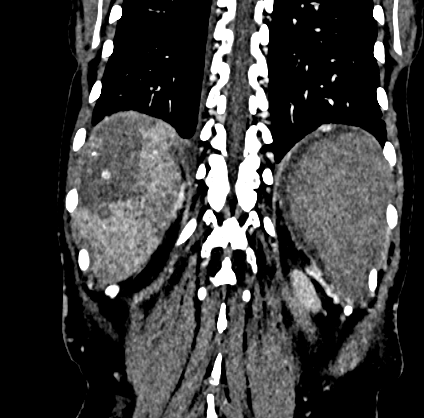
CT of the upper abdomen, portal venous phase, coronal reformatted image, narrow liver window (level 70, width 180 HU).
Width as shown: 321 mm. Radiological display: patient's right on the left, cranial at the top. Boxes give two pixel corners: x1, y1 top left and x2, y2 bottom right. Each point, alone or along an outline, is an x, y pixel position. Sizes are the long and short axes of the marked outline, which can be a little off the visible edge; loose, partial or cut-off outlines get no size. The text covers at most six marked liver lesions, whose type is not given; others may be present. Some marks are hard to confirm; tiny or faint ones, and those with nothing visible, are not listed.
This plane shows at least two marked areas that join into one lesion outside it. (1a) Large poorly enhancing, hypoattenuating part in the right lobe, at (120, 141). (1b) Hypoattenuating part, in the right liver lobe, at (162, 203). Part 1a is hypoattenuating to the liver parenchyma by about 35 HU (50 versus 85 HU). It could be a cluster of lesions or two adjacent lesions that have merged.